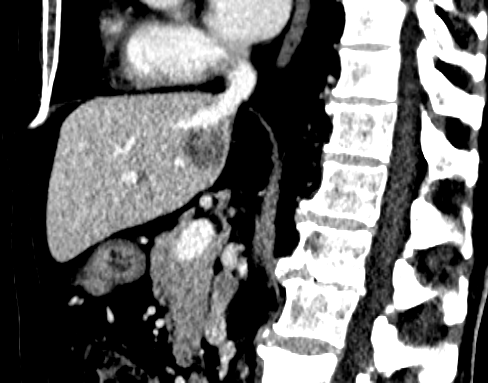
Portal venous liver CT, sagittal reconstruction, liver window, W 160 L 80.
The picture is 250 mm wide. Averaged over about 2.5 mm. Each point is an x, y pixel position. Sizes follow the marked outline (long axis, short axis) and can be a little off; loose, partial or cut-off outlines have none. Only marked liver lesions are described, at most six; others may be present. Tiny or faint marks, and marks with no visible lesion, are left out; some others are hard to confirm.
FINDINGS: There is a round hypoattenuating lesion in the liver, measuring about 24 x 22 mm. It is hypoattenuating to the liver parenchyma by about 40 HU (65 versus 105 HU).
Impression: Round hypoattenuating lesion in the liver, 2.4 cm on this plane.